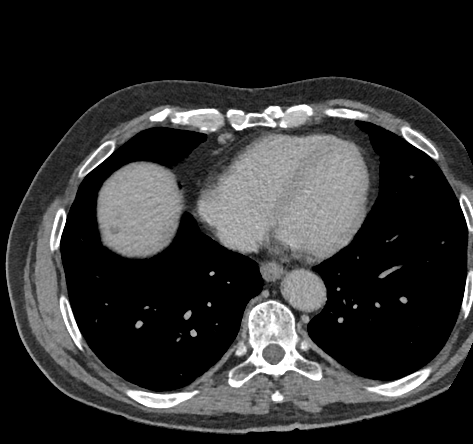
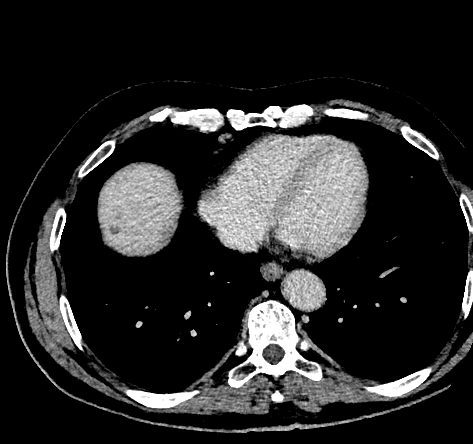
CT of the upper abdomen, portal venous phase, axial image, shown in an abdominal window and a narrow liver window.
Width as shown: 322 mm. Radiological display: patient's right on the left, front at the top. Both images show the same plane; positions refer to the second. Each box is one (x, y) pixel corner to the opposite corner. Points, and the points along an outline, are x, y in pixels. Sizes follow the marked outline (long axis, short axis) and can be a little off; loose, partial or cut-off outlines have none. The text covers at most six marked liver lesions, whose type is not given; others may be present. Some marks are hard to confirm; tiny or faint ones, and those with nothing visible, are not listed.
There is a hypoattenuating lesion in the right hepatic lobe, measuring about 0.6 cm. At this size it is too small to characterize. Position: (110, 226) to (118, 233).